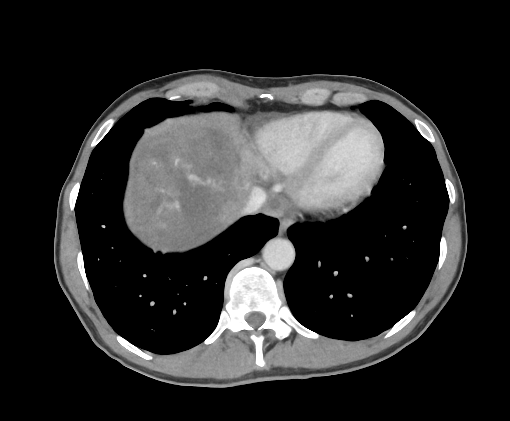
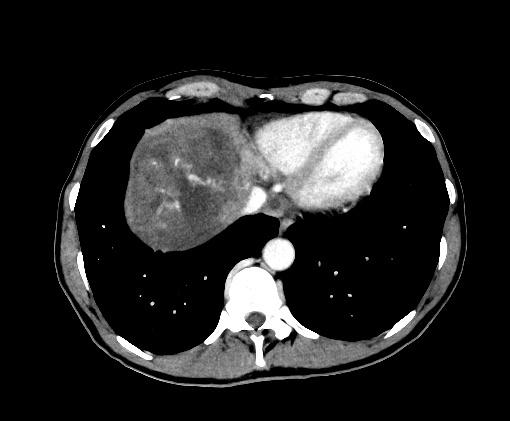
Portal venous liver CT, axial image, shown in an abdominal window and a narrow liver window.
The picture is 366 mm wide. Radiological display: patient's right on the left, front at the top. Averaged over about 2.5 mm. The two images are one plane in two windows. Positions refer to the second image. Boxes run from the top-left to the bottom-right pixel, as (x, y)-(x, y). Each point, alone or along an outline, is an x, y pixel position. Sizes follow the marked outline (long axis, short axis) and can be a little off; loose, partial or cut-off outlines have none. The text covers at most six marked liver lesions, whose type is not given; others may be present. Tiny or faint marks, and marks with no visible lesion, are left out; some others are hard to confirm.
Findings: There is a large hypoattenuating, poorly enhancing lesion in the liver. It measures about 50 HU against about 95 HU in the liver around it. It lies at (171, 205).
IMPRESSION: Large hypoattenuating, poorly enhancing lesion in the liver on this slice.